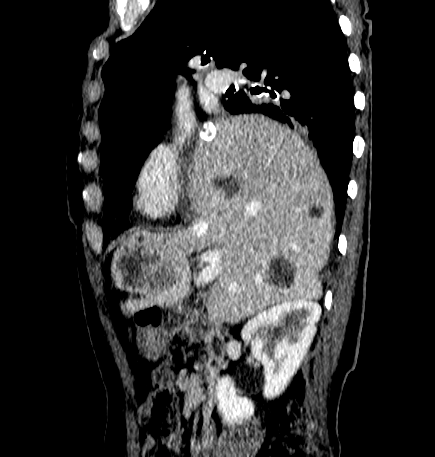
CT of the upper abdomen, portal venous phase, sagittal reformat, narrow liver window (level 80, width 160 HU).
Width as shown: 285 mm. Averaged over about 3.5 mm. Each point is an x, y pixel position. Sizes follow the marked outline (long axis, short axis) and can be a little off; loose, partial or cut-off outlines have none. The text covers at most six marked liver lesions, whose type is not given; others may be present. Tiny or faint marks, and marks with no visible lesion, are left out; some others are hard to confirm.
Description: This plane shows four marked liver lesions. (1) Hypoattenuating lesion, 45 x 35 mm, in the liver, at (142, 266). (2) 22 x 20 mm poorly enhancing, hypoattenuating focal lesion in the right hepatic lobe, toward the back, at (280, 274). (3) Rounded poorly enhancing, hypoattenuating lesion, 18 x 15 mm, in the right lobe, at (228, 185). (4) Rounded hypoattenuating lesion, 10 x 9 mm, in the right lobe, posteriorly, at (316, 211). Lesion 1 is hypoattenuating to the liver parenchyma by about 25 HU (65 versus 90 HU). It enhances only in part, measuring from about 30 to 90 HU.
Summary: Multiple liver lesions, up to 4.5 cm here. All are hypoattenuating to the liver.